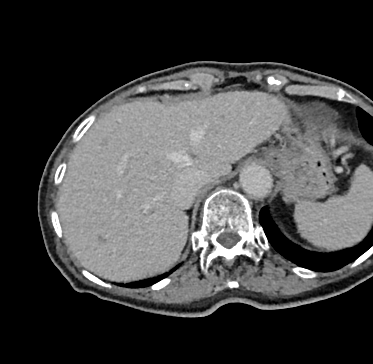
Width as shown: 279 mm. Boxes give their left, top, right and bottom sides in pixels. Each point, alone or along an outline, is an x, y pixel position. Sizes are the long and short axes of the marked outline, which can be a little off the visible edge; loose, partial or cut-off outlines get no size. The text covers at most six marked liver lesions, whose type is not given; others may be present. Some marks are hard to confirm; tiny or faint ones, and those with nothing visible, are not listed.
Liver CT with intravenous contrast, portal venous phase, axial image, soft-tissue window.
On this image: This slice shows a hypoattenuating focal lesion in the right lobe, posteriorly, about 7 x 5 mm. At this size it is too small to characterize. Position: left=98, top=235, right=105, bottom=242.
Conclusion: Hypoattenuating focal lesion in the right lobe, up to 7 mm here.